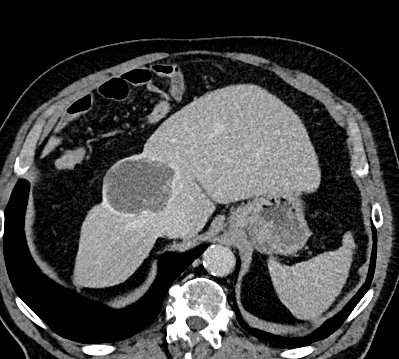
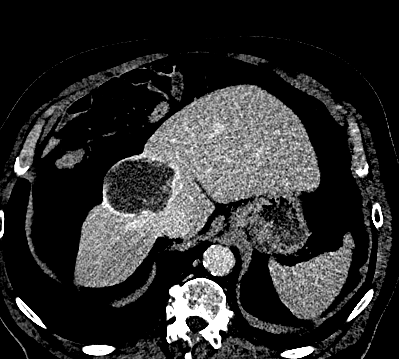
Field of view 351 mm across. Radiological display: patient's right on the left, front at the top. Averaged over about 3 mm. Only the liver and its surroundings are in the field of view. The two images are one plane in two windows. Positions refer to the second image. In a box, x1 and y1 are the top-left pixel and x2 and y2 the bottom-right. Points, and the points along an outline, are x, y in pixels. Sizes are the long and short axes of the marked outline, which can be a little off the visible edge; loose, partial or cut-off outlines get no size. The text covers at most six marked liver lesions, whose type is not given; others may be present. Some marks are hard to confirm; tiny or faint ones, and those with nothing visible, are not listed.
Liver CT with intravenous contrast, portal venous phase, axial image, soft-tissue window, then liver window.
Poorly enhancing, hypoattenuating mass lesion in the liver, subcapsular, about 64 by 50 mm. It measures about 45 HU against about 125 HU in the liver around it. Its margin is well defined. It lies within x1=105 y1=159 x2=173 y2=212.